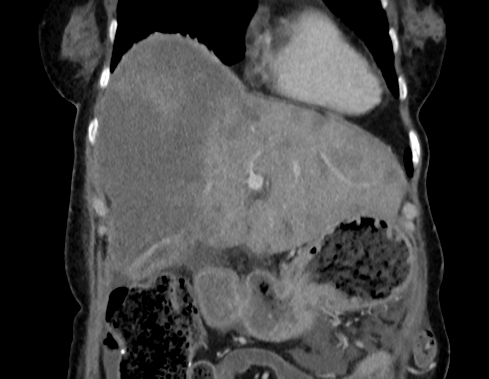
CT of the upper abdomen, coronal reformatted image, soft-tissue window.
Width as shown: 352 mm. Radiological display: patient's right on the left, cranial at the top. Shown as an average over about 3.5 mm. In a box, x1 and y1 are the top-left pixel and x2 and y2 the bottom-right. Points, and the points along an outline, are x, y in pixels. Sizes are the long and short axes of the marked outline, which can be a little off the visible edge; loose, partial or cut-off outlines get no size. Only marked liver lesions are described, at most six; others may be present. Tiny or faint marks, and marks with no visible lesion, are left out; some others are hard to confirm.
On this image: At least four marked liver lesions are seen on this plane. (1) Large hypoattenuating mass in the liver, at (156, 157). (2) Hypoattenuating focal lesion, 11 by 10 mm, in the left hepatic lobe, within x1=384 y1=169 x2=398 y2=182. (3) Hypoattenuating focal lesion, in the left hepatic lobe, at (287, 229). This plane passes near its edge. (4) Hypoattenuating lesion, 9 by 7 mm, in the left liver lobe, within x1=313 y1=118 x2=323 y2=127. Lesion 1 measures about 30 HU against about 50 HU in the liver around it. Its outline is notched, as when neighboring lesions touch.
Conclusion: Multiple liver lesions in both lobes. All are hypoattenuating to the liver.